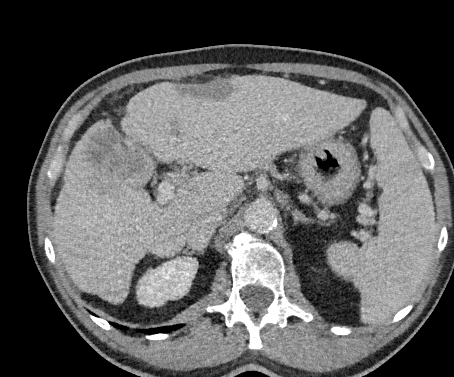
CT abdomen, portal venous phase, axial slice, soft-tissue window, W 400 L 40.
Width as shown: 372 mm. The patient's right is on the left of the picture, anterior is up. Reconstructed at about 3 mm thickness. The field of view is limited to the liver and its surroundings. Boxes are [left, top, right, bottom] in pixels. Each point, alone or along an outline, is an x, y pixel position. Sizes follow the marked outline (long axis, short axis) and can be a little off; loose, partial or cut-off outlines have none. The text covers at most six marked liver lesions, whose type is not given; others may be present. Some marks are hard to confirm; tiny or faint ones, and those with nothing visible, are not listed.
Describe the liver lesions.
One marked liver lesion appears as two separate parts on this slice. (1a) Large hypoattenuating, poorly enhancing part in the right liver lobe, at (102, 148). (1b) 43 x 19 mm hypoattenuating, poorly enhancing part mostly in the left hepatic lobe, subcapsular, outline 219,76 227,79 232,87 231,92 225,98 217,100 204,96 194,96 187,93 183,93 181,91 182,87 184,86 194,83 201,83 209,78 215,79.
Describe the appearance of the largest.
Part 1a's attenuation is about 60 HU; the adjacent liver is about 95 HU.